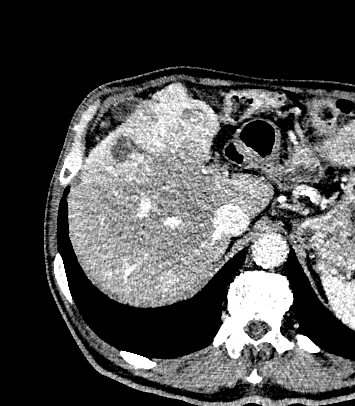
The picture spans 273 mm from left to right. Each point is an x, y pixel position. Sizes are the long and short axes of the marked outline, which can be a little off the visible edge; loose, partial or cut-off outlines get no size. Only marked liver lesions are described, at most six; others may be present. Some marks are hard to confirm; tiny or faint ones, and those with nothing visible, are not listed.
Abdominal CT, portal venous phase, axial slice, liver window, W 180 L 50.
At least two marked liver lesions are seen on this slice. (1) Hypoattenuating focal lesion, 19 by 16 mm, in the right liver lobe, at (120, 149). (2) Hypoattenuating focal lesion, in the left hepatic lobe, at (196, 113). Lesion 1 measures about 35 HU against about 95 HU in the liver around it. It is well circumscribed.